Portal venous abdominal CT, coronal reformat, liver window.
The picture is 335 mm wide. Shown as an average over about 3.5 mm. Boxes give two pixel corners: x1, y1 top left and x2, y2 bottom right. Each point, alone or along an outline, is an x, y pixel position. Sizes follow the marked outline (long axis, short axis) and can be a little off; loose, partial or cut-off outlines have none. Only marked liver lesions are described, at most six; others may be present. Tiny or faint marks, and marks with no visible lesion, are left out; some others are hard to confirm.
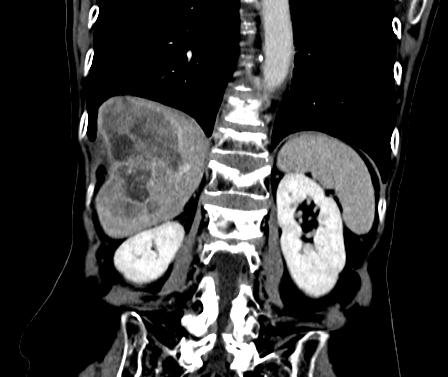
Findings: A lobulated hypoattenuating lesion is seen in the right hepatic lobe, abutting the liver capsule; it measures about 92 by 66 mm overall on this plane. It is hypoattenuating to the liver parenchyma by about 25 HU (65 versus 90 HU). It enhances only in part, measuring from about 30 to 85 HU. It could be a cluster of lesions or two adjacent lesions that have merged. Its edge follows 107,99 145,103 168,120 176,135 182,162 169,172 154,213 125,218 100,205 106,188 117,179 107,136 97,134 105,129 99,117 99,111 104,110 99,104.
Summary: Lobulated hypoattenuating lesion in the right hepatic lobe, 9.2 cm on this plane.